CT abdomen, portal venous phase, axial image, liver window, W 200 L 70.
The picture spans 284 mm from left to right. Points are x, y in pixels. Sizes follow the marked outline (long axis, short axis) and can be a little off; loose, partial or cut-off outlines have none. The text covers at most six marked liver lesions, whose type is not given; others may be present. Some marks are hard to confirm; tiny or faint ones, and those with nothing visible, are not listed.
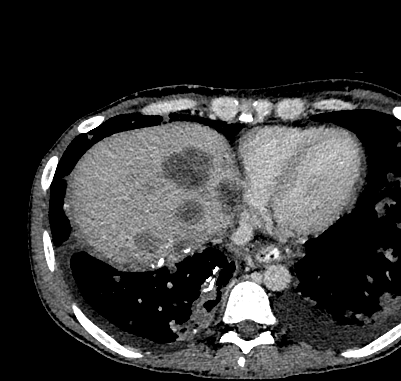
FINDINGS: This slice shows at least five marked areas that join into one lesion outside it. (1a) 36 by 32 mm rounded hypoattenuating, poorly enhancing part in the liver, at (190, 168). (1b) 30 by 20 mm ovoid poorly enhancing, hypoattenuating part in the liver, at (229, 192). (1c) 21 by 18 mm rounded hypoattenuating, poorly enhancing part in the liver, at (191, 212). (1d) 19 by 17 mm hypoattenuating part in the right hepatic lobe, toward the back, at (145, 243). (1e) 12 by 9 mm oval hypoattenuating part in the right hepatic lobe, toward the back, at (181, 245). Part 1a measures about 35 HU against about 85 HU in the liver around it.